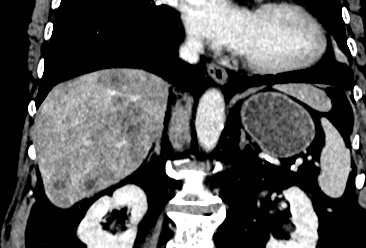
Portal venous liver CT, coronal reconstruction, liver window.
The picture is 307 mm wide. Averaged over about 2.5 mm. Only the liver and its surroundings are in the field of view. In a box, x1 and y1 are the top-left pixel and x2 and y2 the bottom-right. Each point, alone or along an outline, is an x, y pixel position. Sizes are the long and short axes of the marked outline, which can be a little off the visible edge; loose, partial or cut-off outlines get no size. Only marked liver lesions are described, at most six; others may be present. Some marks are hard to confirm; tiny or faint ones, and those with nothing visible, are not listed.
On this image: There are at least five marked areas on this plane; they are parts of at least four liver lesions. (1a) Hypoattenuating part, mostly in the right hepatic lobe, at (134, 124). (1b) Hypoattenuating part in the right hepatic lobe, at (116, 81). (2) Hypoattenuating lesion, in the right liver lobe, at (59, 187). (3) 14 by 13 mm hypoattenuating, poorly enhancing focal lesion in the right lobe, outline 88,177 96,177 98,180 98,187 96,190 93,191 85,190 83,183. (4) Faintly hypoattenuating lesion in the right hepatic lobe, at (107, 175). Part 1a's attenuation is about 70 HU; the adjacent liver is about 90 HU.
Conclusion: Multiple liver lesions in the right lobe. All are hypoattenuating to the liver.